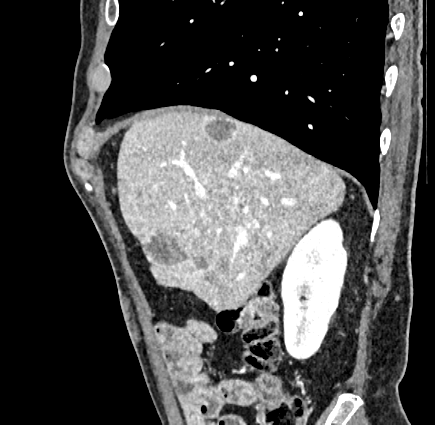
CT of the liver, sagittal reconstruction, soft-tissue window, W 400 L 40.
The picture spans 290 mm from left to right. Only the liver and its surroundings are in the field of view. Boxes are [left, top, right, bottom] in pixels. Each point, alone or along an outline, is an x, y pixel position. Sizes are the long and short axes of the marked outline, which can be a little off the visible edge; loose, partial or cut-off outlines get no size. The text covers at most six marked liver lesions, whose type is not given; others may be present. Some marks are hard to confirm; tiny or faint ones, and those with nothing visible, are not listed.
FINDINGS: Four marked liver lesions are seen on this plane. (1) 28 x 19 mm oval hypoattenuating lesion in the right liver lobe, toward the front, outline 160,233 176,240 185,254 185,259 176,263 163,263 158,262 151,256 147,251 146,243 151,237. (2) Rounded hypoattenuating lesion, 18 x 16 mm, in the right hepatic lobe, outline 219,116 224,117 233,125 229,136 222,140 214,139 207,130 207,125 210,120. (3) Rounded hypoattenuating lesion, in the right hepatic lobe, at (201, 262). This plane passes near its edge. (4) Hypoattenuating lesion, 5 mm, in the right lobe, outline 206,275 211,275 211,280 206,280. At this size, lesion 4 is too small to characterize. Lesion 1 is hypoattenuating to the liver parenchyma by about 90 HU (55 versus 145 HU). Its attenuation is heterogeneous, from about 20 to 100 HU.
Impression: Multiple liver lesions in the right lobe, up to 2.8 cm here. All are hypoattenuating to the liver.